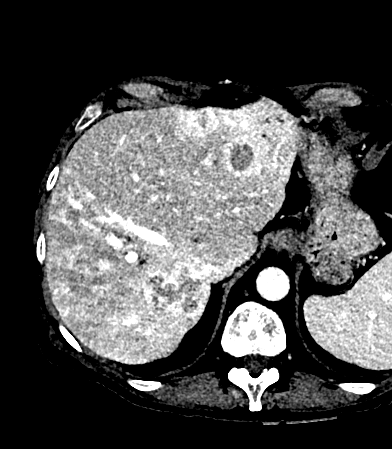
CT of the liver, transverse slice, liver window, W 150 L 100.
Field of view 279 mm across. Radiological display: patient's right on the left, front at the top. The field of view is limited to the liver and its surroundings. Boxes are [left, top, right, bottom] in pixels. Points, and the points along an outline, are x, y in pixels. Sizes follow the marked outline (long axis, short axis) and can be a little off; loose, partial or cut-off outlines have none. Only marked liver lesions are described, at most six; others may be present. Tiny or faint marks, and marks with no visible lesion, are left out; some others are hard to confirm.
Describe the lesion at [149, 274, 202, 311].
Lobulated hypoattenuating lesion mostly in the right hepatic lobe, about 4.0 x 2.4 cm overall. It is hypoattenuating to the liver parenchyma by about 25 HU (120 versus 145 HU). Its attenuation is heterogeneous, from about 90 to 160 HU. It could be a cluster of lesions or two adjacent lesions that have merged.
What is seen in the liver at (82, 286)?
Hypoattenuating lesion in the right liver lobe. It is hypoattenuating to the liver parenchyma by about 20 HU (110 versus 130 HU).
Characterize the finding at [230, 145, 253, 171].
Round hypoattenuating lesion in the left hepatic lobe, about 2.0 x 1.8 cm. It measures about 100 HU against about 145 HU in the liver around it.